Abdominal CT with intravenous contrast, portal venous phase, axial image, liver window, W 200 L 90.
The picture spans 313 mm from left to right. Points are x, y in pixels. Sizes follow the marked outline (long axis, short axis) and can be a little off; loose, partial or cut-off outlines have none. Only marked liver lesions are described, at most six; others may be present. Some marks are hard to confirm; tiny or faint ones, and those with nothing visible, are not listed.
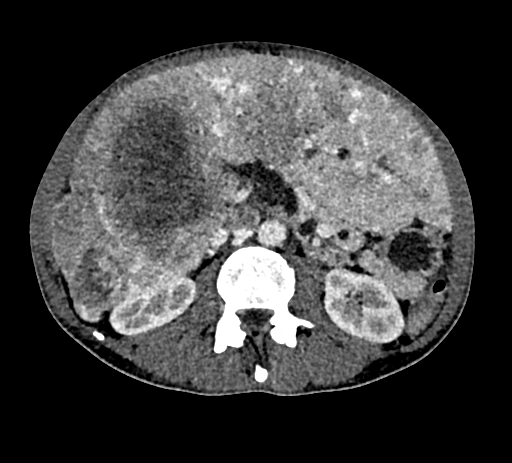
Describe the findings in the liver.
This slice shows at least five marked areas, which belong to at least four liver lesions. (1a) Large hypoattenuating part mainly in the right lobe, at (157, 178). (1b) Large lobulated hypoattenuating part in the left lobe, at (275, 126). (2) Lesion in the right lobe, at (101, 282). (3) Hypoattenuating lesion in the left liver lobe, at (418, 194). (4) Hypoattenuating lesion in the left hepatic lobe, at (414, 142). This slice passes near its lower end.
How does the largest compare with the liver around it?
Part 1a's attenuation is about 55 HU; the adjacent liver is about 100 HU. It is partially enhancing, ranging from about 30 to 85 HU.